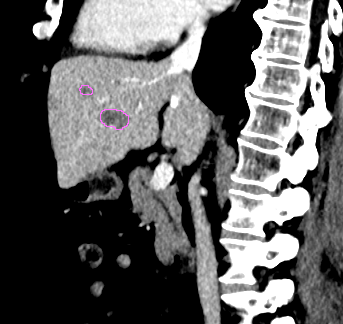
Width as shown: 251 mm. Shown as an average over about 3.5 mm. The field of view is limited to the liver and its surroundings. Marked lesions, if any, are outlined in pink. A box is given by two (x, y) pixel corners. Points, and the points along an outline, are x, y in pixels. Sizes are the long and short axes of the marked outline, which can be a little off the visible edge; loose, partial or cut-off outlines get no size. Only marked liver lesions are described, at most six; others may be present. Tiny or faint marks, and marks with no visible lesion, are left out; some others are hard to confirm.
Liver CT with intravenous contrast, portal venous phase, sagittal reformatted image, narrow liver window (level 80, width 150 HU).
- Findings: Two focal liver lesions are marked on this plane. (1) 20 x 13 mm hypoattenuating lesion in the left hepatic lobe, at (114, 118). (2) Hypoattenuating lesion, 9 x 6 mm, in the left liver lobe, at (85, 90). Lesion 2 is too small to characterize.
- Appearance: Lesion 1 is hypoattenuating to the liver parenchyma by about 35 HU (70 versus 105 HU).
- Impression: Two liver lesions in the left lobe, the largest 2.0 cm on this plane.